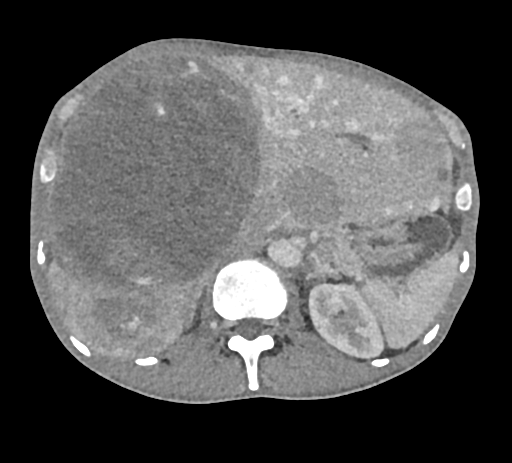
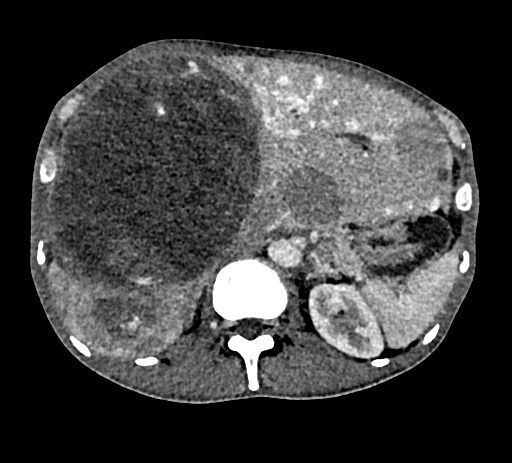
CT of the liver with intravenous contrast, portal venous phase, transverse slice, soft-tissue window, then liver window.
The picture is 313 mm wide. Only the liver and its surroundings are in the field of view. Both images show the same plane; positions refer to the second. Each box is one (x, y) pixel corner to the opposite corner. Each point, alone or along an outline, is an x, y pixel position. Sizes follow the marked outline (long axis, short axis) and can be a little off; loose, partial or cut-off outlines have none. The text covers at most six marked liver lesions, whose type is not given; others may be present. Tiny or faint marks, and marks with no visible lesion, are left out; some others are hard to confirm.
At least three marked liver lesions are seen on this slice. (1) Lobulated hypoattenuating lesion, 18.2 x 16.9 cm overall, in the liver, within (53, 56) to (344, 342). (2) Faintly hypoattenuating lesion, 4.3 x 3.0 cm, in the left lobe, outline 420,119 431,122 438,130 444,146 441,167 446,173 445,180 438,179 433,171 407,170 396,152 394,145 396,131 404,123. (3) 0.6 x 0.4 cm hypoattenuating lesion in the left hepatic lobe, outline 247,65 255,65 254,70 249,71 246,67. Lesion 3 is too small to characterize. Lesion 1 is hypoattenuating to the liver parenchyma by about 55 HU (40 versus 95 HU). It is partially enhancing, ranging from about 15 to 80 HU. It could be a cluster of lesions or two adjacent lesions that have merged.